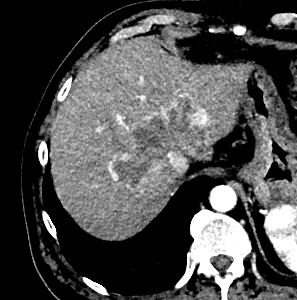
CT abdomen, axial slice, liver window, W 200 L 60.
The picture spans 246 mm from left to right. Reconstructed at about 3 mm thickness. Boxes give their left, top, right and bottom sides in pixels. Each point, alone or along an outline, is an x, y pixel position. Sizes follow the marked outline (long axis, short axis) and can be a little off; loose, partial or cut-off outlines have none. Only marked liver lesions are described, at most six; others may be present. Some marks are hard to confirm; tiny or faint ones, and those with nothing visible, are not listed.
Large hypoattenuating lesion in the liver. It measures about 55 HU against about 75 HU in the liver around it. Its outline is notched, as when neighboring lesions touch. It lies at (159, 136).